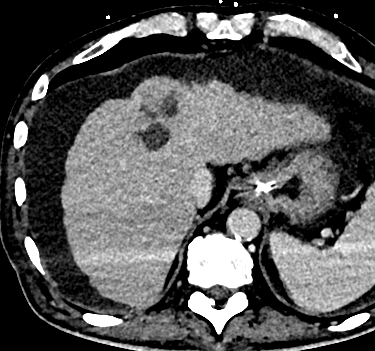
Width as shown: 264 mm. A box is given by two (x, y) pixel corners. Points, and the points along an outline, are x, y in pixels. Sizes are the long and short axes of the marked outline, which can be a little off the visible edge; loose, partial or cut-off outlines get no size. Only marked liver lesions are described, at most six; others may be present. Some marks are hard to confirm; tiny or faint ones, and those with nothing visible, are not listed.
Abdominal CT, axial slice, liver window, W 150 L 80.
A lobulated hypoattenuating mass lesion is seen in the liver. It is hypoattenuating to the liver parenchyma by about 45 HU (50 versus 95 HU). Its attenuation is heterogeneous, from about 30 to 85 HU. Its outline is notched, as when neighboring lesions touch. It lies at (153, 135).